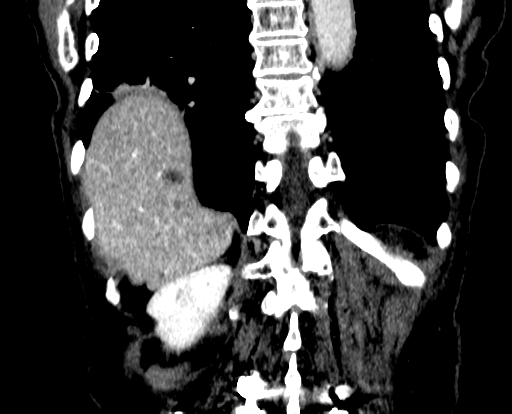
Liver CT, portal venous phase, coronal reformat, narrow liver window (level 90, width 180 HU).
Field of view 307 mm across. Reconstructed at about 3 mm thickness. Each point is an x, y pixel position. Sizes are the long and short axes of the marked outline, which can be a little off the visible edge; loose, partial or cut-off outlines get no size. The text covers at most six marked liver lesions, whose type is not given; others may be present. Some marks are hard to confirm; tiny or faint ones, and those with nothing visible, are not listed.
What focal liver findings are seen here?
There is an ovoid hypoattenuating, poorly enhancing lesion in the right hepatic lobe, measuring about 12 by 9 mm.
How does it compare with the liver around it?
Its attenuation is about 55 HU; the adjacent liver is about 105 HU.
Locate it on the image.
Location on the image: (172, 175).